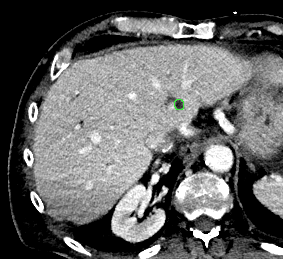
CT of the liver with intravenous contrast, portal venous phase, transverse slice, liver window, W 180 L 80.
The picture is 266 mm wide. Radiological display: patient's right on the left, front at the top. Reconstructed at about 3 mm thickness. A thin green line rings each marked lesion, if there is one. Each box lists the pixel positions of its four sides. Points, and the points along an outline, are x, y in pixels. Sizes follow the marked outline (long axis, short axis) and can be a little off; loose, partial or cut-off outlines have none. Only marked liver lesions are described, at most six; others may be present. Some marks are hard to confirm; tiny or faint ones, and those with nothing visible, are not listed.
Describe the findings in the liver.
This slice shows a hypoattenuating lesion in the left hepatic lobe, about 9 mm. At this size it is too small to characterize.